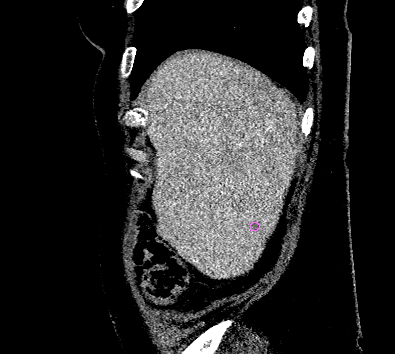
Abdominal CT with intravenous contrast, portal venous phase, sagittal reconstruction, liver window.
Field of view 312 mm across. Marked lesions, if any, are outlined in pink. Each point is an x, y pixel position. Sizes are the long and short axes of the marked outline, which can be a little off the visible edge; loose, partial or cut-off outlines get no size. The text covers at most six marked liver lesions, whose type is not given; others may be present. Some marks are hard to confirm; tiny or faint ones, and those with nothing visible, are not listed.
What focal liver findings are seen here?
Hypoattenuating focal lesion in the right liver lobe, toward the back, about 0.7 cm. It is too small to characterize.